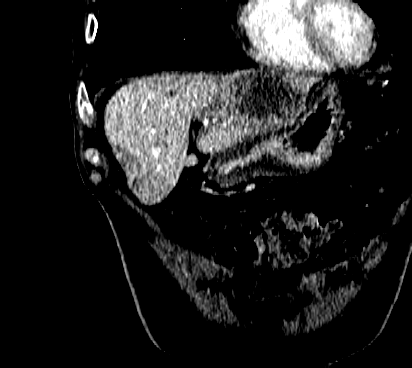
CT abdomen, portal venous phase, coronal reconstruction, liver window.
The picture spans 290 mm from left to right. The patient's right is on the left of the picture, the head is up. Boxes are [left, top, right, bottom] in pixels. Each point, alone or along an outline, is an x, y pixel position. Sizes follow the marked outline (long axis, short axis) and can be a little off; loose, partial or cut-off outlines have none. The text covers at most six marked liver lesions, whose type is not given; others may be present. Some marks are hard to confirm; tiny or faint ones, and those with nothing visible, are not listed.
Findings: Two marked liver lesions are seen on this plane. (1) Hypoattenuating lesion, 5.2 x 4.3 cm, in the left lobe, outline 262,65 268,65 269,68 276,70 285,80 291,82 292,85 300,87 303,96 299,108 288,120 275,120 274,122 266,122 265,125 251,125 244,117 236,113 230,87 234,77 241,73 248,73 249,70 261,68. (2) Hypoattenuating lesion, in the right lobe, at (126, 159). Only its margin lies in this plane. Lesion 1 is hypoattenuating to the liver parenchyma by about 55 HU (50 versus 105 HU). It is partially enhancing, ranging from about 20 to 90 HU.
Conclusion: Two liver lesions in both lobes, the largest 5.2 cm on this plane.